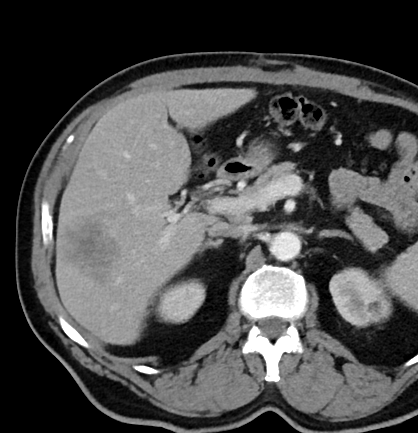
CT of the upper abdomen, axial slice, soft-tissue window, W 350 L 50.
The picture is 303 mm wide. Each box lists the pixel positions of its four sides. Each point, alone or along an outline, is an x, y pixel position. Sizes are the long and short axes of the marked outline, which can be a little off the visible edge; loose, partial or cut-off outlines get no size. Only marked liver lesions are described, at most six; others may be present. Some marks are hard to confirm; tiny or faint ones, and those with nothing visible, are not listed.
This slice shows a hypoattenuating lesion in the right liver lobe, about 52 x 41 mm. It measures about 60 HU against about 90 HU in the liver around it. It lies within left=61, top=215, right=120, bottom=283.